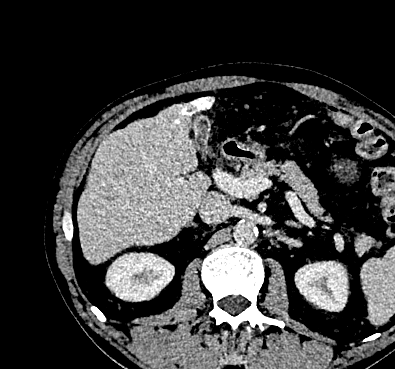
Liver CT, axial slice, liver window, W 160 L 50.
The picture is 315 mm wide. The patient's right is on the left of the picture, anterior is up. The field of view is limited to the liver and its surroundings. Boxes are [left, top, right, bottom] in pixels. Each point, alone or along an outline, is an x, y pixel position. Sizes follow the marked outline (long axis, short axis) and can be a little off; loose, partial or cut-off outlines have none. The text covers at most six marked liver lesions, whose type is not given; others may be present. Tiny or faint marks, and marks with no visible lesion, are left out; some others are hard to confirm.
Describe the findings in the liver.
This slice shows a hyperattenuating lesion in the left lobe, abutting the liver capsule, about 22 by 8 mm.
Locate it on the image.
It lies within [185, 97, 209, 113].